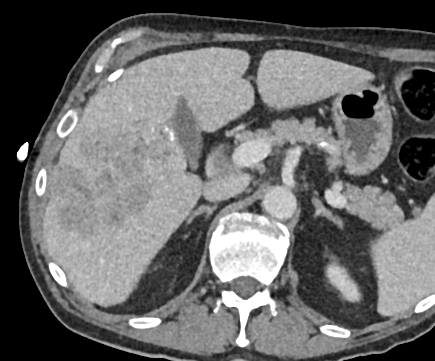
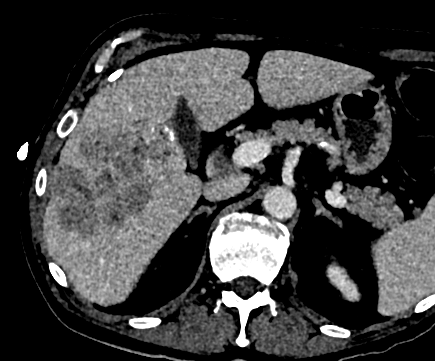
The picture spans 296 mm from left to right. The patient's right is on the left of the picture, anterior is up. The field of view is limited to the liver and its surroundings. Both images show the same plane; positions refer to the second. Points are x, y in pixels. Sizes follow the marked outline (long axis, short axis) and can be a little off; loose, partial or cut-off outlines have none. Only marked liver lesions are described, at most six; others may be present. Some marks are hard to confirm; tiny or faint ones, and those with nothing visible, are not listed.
Portal venous liver CT, axial slice, soft-tissue window, then liver window.
This slice shows a hypoattenuating mass lesion mainly in the right lobe, about 101 x 63 mm. It is hypoattenuating to the liver parenchyma by about 25 HU (85 versus 110 HU). It enhances unevenly, from about 60 to 110 HU.